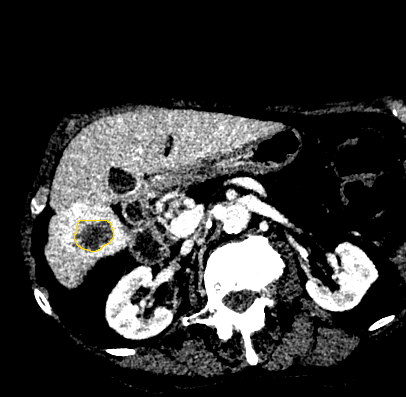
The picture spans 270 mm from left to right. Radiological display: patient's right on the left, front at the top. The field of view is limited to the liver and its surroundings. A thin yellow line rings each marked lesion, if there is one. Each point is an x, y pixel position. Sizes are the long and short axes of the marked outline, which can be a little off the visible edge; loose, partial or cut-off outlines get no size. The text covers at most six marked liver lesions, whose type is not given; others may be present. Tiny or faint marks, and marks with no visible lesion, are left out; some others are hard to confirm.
Liver CT, portal venous phase, axial image, liver window.
This slice shows a hypoattenuating lesion in the right liver lobe, about 26 by 20 mm. Its attenuation is about 50 HU; the adjacent liver is about 140 HU. It is partially enhancing, ranging from about 30 to 105 HU.